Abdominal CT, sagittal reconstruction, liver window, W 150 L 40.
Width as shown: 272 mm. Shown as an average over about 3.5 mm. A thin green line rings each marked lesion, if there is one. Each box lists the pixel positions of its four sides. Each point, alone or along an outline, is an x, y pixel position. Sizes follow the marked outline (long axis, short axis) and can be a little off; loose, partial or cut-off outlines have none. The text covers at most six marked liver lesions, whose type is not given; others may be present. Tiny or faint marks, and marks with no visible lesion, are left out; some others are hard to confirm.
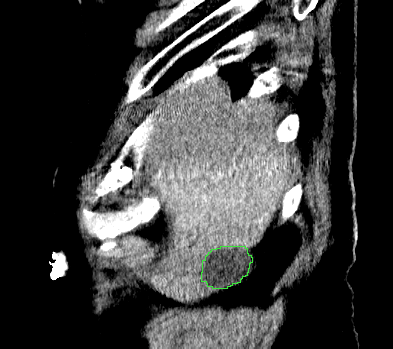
A hypoattenuating lesion is seen in the right liver lobe; it measures about 37 by 27 mm on this plane. It is hypoattenuating to the liver parenchyma by about 35 HU (15 versus 50 HU).